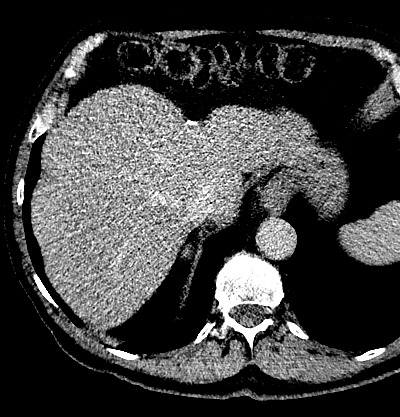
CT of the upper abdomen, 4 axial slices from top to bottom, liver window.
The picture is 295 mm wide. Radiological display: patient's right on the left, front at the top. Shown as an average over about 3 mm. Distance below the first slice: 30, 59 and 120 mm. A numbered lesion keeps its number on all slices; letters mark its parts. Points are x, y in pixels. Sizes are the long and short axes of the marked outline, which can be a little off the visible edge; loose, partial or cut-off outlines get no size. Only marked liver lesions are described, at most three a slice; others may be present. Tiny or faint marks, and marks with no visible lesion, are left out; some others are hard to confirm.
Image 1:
No marked lesion here.
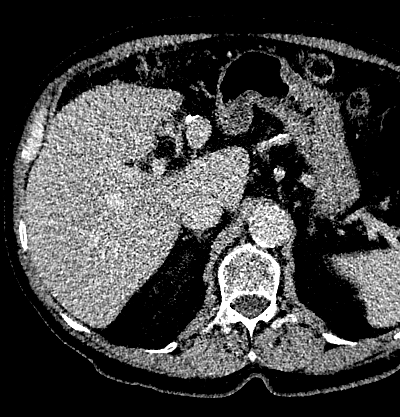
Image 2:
No liver lesion is outlined on this slice.
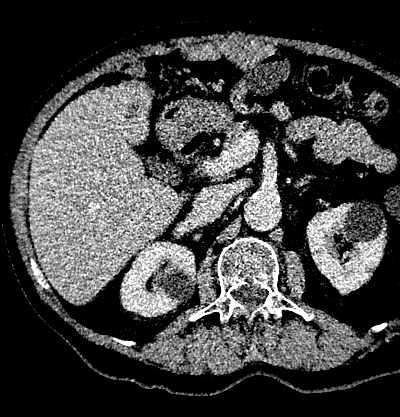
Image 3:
(1) There is a hypoattenuating lesion in the liver, measuring about 14 by 9 mm. Its attenuation is about 35 HU; the adjacent liver is about 70 HU. Position: (134, 109).
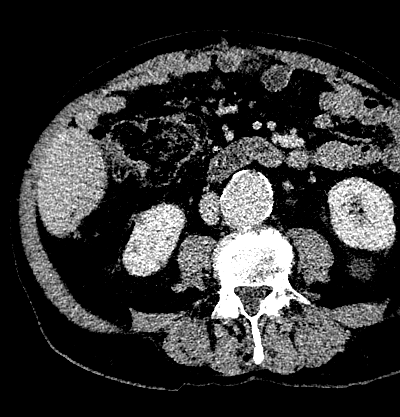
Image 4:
(2) A hypoattenuating lesion is seen in the right hepatic lobe; it measures about 4 mm on this slice. It is too small to characterize. Position: (72, 215).
Conclusion: Two liver lesions are marked in the scan. The largest is 1.3 x 1.5 x 1.4 cm in extent (transverse x anteroposterior x craniocaudal), about 0.74 mL.